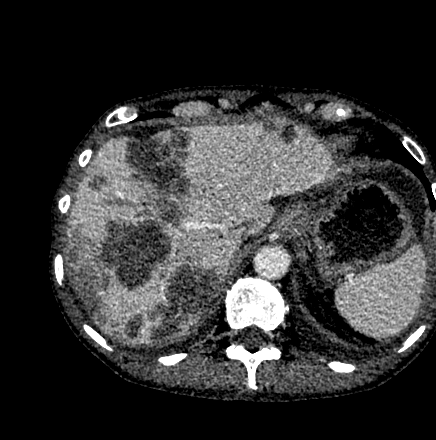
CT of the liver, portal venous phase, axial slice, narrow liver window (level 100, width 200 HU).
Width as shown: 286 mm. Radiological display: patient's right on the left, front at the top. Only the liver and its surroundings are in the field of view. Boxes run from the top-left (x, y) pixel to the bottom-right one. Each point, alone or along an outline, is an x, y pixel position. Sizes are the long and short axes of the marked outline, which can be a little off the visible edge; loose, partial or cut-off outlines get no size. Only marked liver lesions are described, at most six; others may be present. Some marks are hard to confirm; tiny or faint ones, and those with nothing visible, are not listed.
This slice shows six marked areas, which belong to three liver lesions. (1a) Hypoattenuating part, 110 by 45 mm overall, mainly in the right lobe, outline 172,128 182,129 189,135 184,162 189,186 180,200 185,216 178,225 166,228 170,249 163,262 144,284 128,288 101,266 95,256 109,221 136,223 144,218 149,205 148,192 132,177 126,161 128,140 139,131. (1b) Hypoattenuating part, 62 by 36 mm, mostly in the right hepatic lobe, outline 184,266 214,271 217,274 222,287 219,299 214,310 208,316 193,324 178,338 165,344 157,344 151,339 152,329 157,322 157,320 152,316 152,313 165,299 166,287 169,278 179,268. (2) Hypoattenuating focal lesion in the left lobe, at (271, 124). (1c) 15 by 11 mm hypoattenuating, poorly enhancing part in the right hepatic lobe, posteriorly, outline 134,316 139,316 141,318 142,326 136,337 130,337 127,335 125,328 127,322. (3) Rounded hypoattenuating lesion in the right lobe, at (97, 182). This slice passes near its lower end. (1d) Hypoattenuating part, in the right liver lobe, toward the back, at (100, 320). Part 1a's attenuation is about 55 HU; the adjacent liver is about 115 HU. It enhances only in part, measuring from about 30 to 95 HU. Its outline is notched, as when neighboring lesions touch.